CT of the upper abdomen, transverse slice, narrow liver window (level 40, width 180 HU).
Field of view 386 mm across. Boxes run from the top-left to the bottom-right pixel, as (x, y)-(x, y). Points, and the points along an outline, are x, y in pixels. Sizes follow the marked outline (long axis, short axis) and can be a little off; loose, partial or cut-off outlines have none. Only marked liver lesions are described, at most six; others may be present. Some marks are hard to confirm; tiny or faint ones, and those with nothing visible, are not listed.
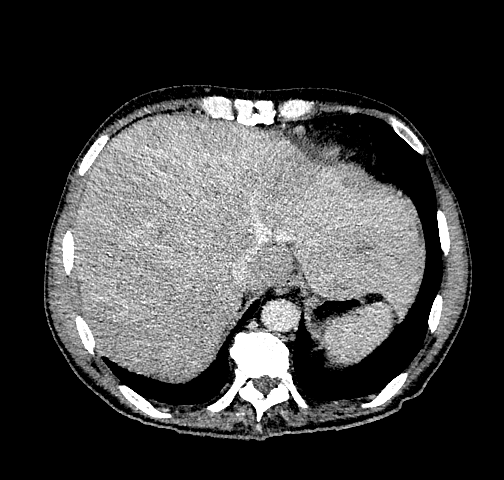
Findings: A hypoattenuating lesion is seen in the left liver lobe. Position: (358, 249).
Summary: Hypoattenuating lesion in the left liver lobe.